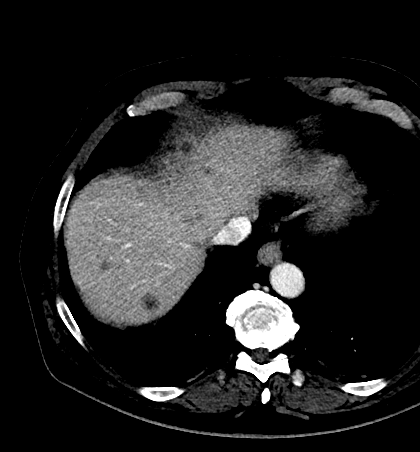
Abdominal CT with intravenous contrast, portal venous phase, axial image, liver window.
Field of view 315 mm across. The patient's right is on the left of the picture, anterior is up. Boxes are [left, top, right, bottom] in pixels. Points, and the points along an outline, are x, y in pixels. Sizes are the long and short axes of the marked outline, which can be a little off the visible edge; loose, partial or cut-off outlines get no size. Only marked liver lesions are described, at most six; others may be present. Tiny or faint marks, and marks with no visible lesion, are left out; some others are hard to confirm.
FINDINGS: This slice shows three marked liver lesions. (1) Hypoattenuating lesion, in the liver, at (177, 147). This slice passes near its upper end. (2) Hypoattenuating, poorly enhancing lesion, 14 x 11 mm, in the right lobe, posteriorly, within [142, 294, 158, 309]. (3) 6 mm hypoattenuating focal lesion in the right liver lobe, within [101, 263, 108, 269]. At this size, lesion 3 is too small to characterize. Lesion 1 is hypoattenuating to the liver parenchyma by about 35 HU (60 versus 95 HU). It enhances only in part, measuring from about 20 to 85 HU.
IMPRESSION: Three liver lesions on this slice. All are hypoattenuating to the liver.